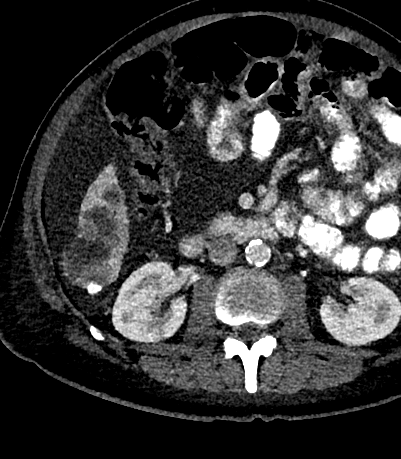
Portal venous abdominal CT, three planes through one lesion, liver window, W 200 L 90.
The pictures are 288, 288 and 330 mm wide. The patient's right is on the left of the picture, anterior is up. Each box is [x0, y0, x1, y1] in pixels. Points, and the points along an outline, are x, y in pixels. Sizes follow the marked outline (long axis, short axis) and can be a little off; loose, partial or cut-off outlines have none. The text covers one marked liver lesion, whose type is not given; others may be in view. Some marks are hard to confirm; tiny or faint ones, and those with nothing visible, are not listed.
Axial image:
There is a large mass lesion in the right liver lobe. It is partially enhancing, ranging from about 15 to 85 HU. It lies at (85, 257).
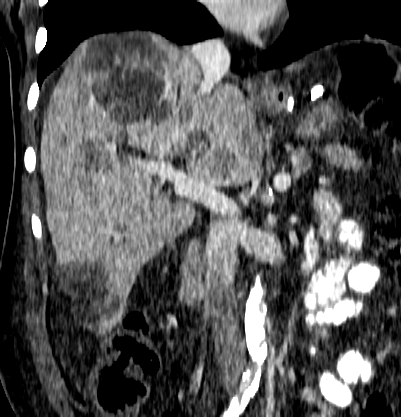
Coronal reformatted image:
55 by 44 mm. It lies within [55, 259, 120, 325].
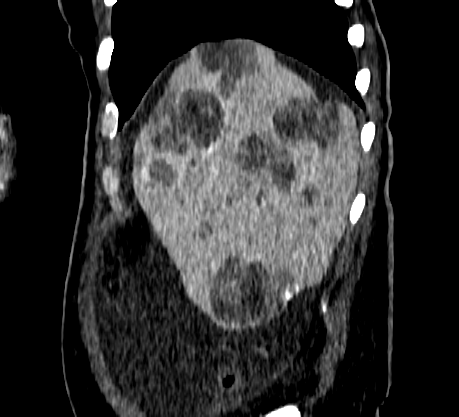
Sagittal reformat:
Position: (241, 292).
Conclusion: Large mass lesion in the right liver lobe.